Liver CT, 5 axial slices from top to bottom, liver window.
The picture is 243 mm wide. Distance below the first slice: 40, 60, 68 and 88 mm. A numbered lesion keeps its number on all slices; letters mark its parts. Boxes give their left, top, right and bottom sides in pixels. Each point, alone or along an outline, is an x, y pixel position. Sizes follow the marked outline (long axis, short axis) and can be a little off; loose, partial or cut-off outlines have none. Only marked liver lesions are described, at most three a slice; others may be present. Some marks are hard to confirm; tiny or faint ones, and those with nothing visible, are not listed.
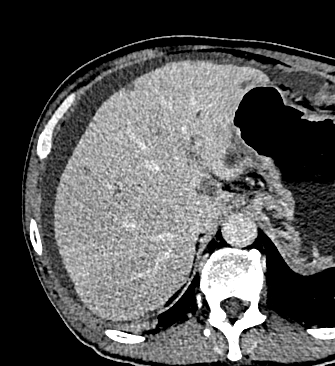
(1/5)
This slice shows four marked liver lesions. (1) 1.7 x 1.4 cm rounded hypoattenuating lesion in the liver, within left=196, top=178, right=218, bottom=196. (2) 1.4 x 1.3 cm hypoattenuating lesion in the left hepatic lobe, within left=223, top=149, right=241, bottom=167. (3) Hypoattenuating focal lesion, 0.8 x 0.6 cm, in the liver, within left=124, top=83, right=134, bottom=91. Lesion 3 is too small to characterize. Lesion 1's attenuation is about 40 HU; the adjacent liver is about 75 HU.
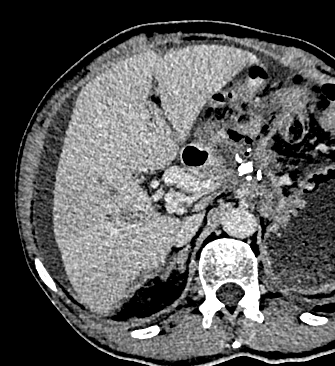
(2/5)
This slice shows two marked liver lesions. (4) Hypoattenuating focal lesion in the right hepatic lobe, at (128, 216). (5) Hypoattenuating lesion, 0.6 cm, in the right lobe, within left=109, top=188, right=117, bottom=195. At this size, lesion 5 is too small to characterize. Lesion 4's attenuation is about 50 HU; the adjacent liver is about 75 HU.
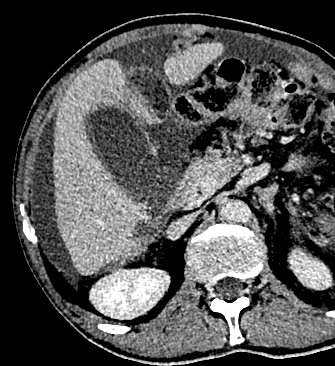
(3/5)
(6) Round hypoattenuating lesion in the right hepatic lobe, about 1.8 x 1.7 cm. Its attenuation is about 30 HU; the adjacent liver is about 70 HU. It lies within left=133, top=221, right=156, bottom=244.
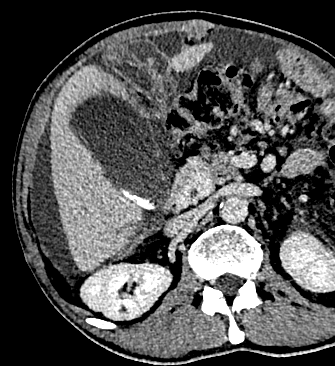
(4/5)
(6) Hypoattenuating lesion in the right hepatic lobe. Its attenuation is about 30 HU; the adjacent liver is about 65 HU. Position: (138, 233).
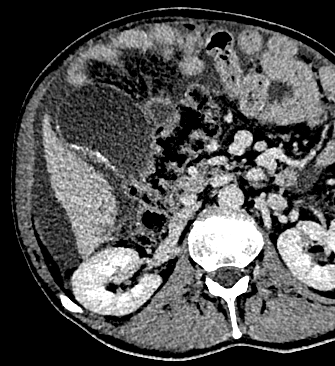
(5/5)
(7) A hypoattenuating lesion is seen in the right lobe. It lies at (106, 230).
Conclusion: The scan holds more than 15 marked liver lesions in both lobes.